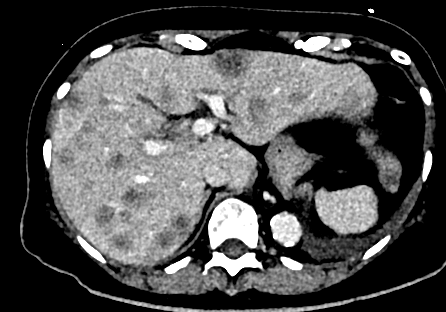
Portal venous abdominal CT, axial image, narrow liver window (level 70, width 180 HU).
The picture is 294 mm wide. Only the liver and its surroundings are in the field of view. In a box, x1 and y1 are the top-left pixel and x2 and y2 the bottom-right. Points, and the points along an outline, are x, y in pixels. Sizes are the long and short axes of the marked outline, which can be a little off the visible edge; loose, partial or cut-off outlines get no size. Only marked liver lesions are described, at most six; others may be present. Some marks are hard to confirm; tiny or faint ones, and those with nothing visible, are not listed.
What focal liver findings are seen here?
There are at least 11 marked areas on this slice; they are parts of at least nine liver lesions. (1a) Hypoattenuating part in the right hepatic lobe, toward the back, 4.7 x 2.8 cm overall, outline 136,184 148,187 153,196 147,206 140,210 128,223 121,225 120,227 129,231 133,237 132,246 128,250 121,251 112,245 110,232 96,223 94,214 102,206 109,206 118,211 121,208 120,197 122,193 129,186. (1b) Oval hypoattenuating part, 2.9 x 1.7 cm, in the liver, outline 180,214 189,219 191,223 190,234 173,248 161,249 156,247 154,244 154,235 156,231 165,225 173,216. (2) 2.6 x 2.0 cm hypoattenuating, poorly enhancing lesion in the left lobe, outline 233,49 246,51 249,54 249,63 243,74 239,77 228,79 217,72 212,64 212,58 218,51. (3) 2.1 x 1.8 cm rounded hypoattenuating focal lesion in the liver, outline 253,94 264,95 271,101 271,107 268,114 258,124 250,122 246,118 244,112 245,101 250,95. (4a) Hypoattenuating part in the right hepatic lobe, at (66, 157). It is larger on the slices below. (4b) Oval hypoattenuating part in the right lobe, at (115, 162). It is larger on the slices below.
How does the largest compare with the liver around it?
Part 1a measures about 75 HU against about 100 HU in the liver around it. It enhances unevenly, from about 45 to 100 HU. It could be a cluster of lesions or two adjacent lesions that have merged.